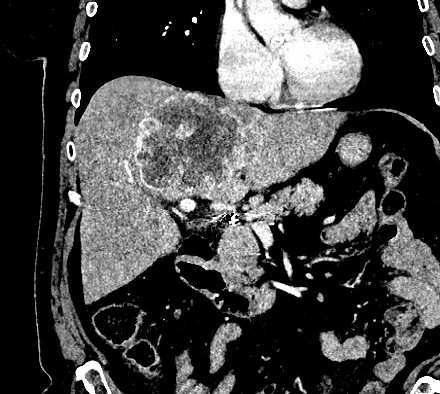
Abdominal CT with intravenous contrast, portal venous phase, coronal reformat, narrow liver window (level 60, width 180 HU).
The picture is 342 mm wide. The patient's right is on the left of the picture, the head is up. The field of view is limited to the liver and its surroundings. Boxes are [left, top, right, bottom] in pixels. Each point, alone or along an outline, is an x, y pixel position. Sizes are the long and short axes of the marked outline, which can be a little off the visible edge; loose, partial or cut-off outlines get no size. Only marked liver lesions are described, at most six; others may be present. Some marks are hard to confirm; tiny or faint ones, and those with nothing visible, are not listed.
- Findings: A large hypoattenuating lesion is seen in the liver.
- Appearance: Its attenuation is about 50 HU; the adjacent liver is about 80 HU. It enhances only in part, measuring from about 20 to 100 HU.
- Position: (196, 139).
- Impression: Large hypoattenuating lesion in the liver.